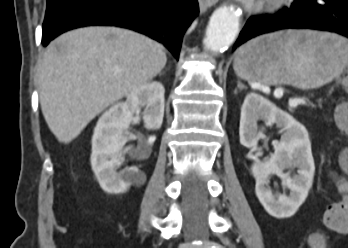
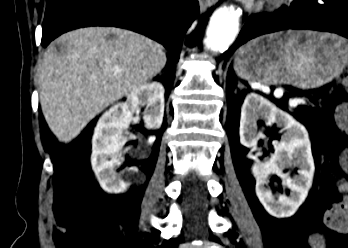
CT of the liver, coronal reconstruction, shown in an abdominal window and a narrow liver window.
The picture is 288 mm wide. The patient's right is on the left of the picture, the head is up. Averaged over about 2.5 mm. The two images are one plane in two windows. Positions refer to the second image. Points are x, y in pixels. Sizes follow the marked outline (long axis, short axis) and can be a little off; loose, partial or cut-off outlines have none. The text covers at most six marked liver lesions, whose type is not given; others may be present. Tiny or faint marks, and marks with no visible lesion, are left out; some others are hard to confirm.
- Findings: Two focal liver lesions are marked on this plane. (1) Hypoattenuating focal lesion, in the right liver lobe, subcapsular, at (60, 48). (2) Hypoattenuating lesion, 1.1 x 0.8 cm, in the right hepatic lobe, at (109, 37).
- Appearance: Lesion 1 is hypoattenuating to the liver parenchyma by about 30 HU (60 versus 90 HU).
- Impression: Multiple liver lesions in the right lobe.